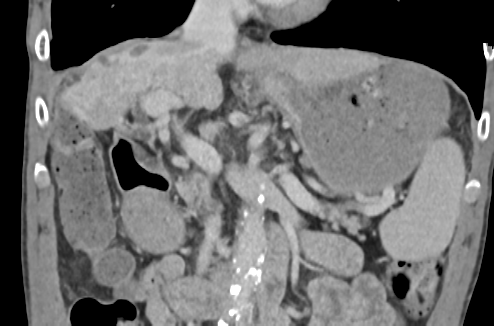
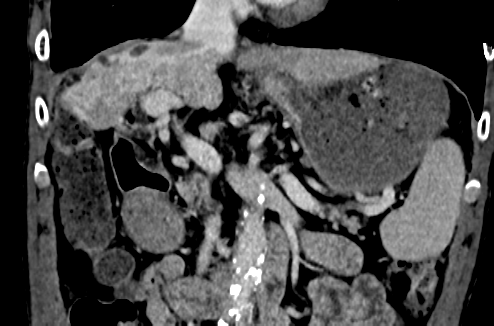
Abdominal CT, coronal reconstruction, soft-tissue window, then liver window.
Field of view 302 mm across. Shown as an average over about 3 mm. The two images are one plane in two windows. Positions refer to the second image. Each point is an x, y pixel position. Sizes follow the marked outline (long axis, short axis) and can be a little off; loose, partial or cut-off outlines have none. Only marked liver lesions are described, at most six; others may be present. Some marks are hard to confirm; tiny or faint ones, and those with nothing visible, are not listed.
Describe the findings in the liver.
Two marked liver lesions are seen on this plane. (1) Hypoattenuating lesion, 11 x 7 mm, in the right liver lobe, at (136, 51). (2) Hypoattenuating lesion in the right liver lobe, subcapsular, at (100, 59).
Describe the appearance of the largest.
Lesion 1's attenuation is about 55 HU; the adjacent liver is about 120 HU. It is well circumscribed.